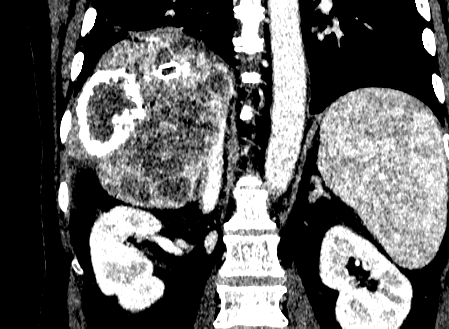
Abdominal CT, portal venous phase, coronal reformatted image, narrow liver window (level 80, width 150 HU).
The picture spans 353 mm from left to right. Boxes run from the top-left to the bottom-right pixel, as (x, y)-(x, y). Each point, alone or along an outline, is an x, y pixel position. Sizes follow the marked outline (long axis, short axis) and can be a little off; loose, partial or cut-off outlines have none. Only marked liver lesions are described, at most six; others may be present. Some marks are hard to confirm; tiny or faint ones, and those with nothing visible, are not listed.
Large heterogeneous mass lesion in the right hepatic lobe, abutting the liver capsule. It contains markedly hyperattenuating material (over 500 HU) at (100, 150). It lies at (144, 127).